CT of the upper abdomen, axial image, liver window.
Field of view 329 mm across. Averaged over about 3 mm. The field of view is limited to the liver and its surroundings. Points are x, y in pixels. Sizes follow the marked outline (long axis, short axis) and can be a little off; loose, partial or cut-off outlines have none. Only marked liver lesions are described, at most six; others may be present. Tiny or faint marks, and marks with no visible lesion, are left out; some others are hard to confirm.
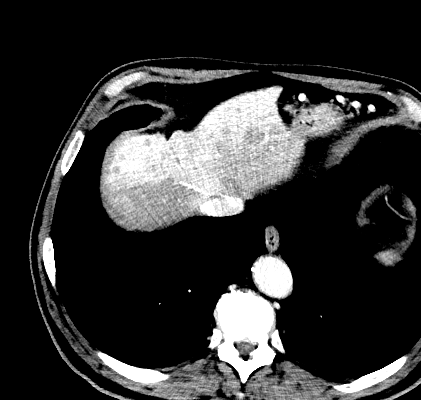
A rounded lesion is seen in the left liver lobe; it measures about 1.6 x 1.5 cm on this slice. Position: (253, 136).